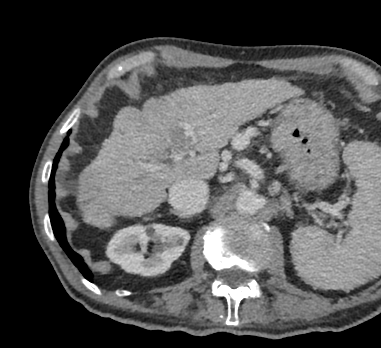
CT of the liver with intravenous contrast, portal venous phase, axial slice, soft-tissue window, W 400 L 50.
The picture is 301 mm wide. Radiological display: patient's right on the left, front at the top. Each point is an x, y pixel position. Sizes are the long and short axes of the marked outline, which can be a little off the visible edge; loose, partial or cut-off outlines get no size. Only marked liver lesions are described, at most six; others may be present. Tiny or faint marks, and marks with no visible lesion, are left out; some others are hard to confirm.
Two marked liver lesions are seen on this slice. (1) Hypoattenuating lesion in the liver, at (174, 139). (2) Hypoattenuating lesion in the right hepatic lobe, at (86, 202). Lesion 1 is hypoattenuating to the liver parenchyma by about 20 HU (75 versus 95 HU).